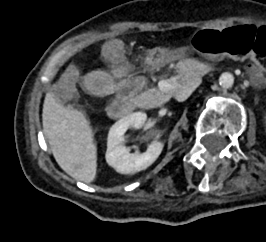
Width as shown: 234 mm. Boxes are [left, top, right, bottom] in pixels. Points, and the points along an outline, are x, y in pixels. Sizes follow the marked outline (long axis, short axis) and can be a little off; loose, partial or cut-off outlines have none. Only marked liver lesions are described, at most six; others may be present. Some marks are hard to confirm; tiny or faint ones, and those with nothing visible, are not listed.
CT of the liver, portal venous phase, axial slice, soft-tissue window.
Description: Round hypoattenuating lesion in the right liver lobe, toward the back, about 10 by 8 mm. It measures about 80 HU against about 110 HU in the liver around it. Outline: 76,162 80,162 82,164 82,167 79,170 75,171 73,169 73,164.
Conclusion: Round hypoattenuating lesion in the right liver lobe, 1.0 cm on this slice.